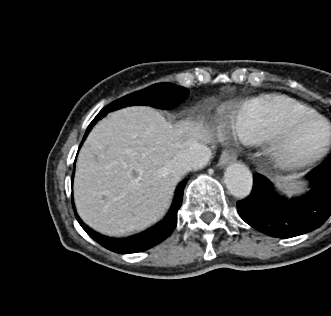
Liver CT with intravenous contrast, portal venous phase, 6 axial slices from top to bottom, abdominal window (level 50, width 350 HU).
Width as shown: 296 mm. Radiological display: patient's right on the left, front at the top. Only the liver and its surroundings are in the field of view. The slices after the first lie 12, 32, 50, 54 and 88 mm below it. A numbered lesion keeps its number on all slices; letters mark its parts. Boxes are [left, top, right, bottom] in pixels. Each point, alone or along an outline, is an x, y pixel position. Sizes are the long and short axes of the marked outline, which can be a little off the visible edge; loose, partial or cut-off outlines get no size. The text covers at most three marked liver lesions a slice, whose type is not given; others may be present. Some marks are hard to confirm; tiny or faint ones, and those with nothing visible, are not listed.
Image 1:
Three marked liver lesions are seen on this slice. (1) 7 mm hypoattenuating lesion in the right liver lobe, within [131, 171, 138, 177]. (2) 4 mm hypoattenuating lesion in the right hepatic lobe, within [102, 196, 105, 199]. (3) Hypoattenuating focal lesion, 4 mm, in the right liver lobe, within [95, 156, 97, 159]. At this size, all are too small to characterize.
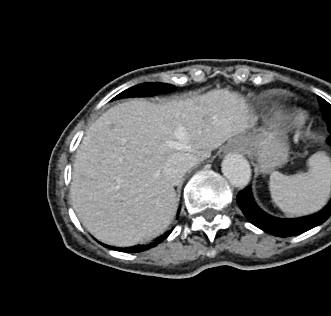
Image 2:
At least two marked liver lesions are seen on this slice. (4) 5 mm hypoattenuating focal lesion in the right liver lobe, within [110, 124, 114, 128]. (5) Hypoattenuating focal lesion, 4 mm, in the right liver lobe, within [80, 175, 84, 178]. At this size, both are too small to characterize.
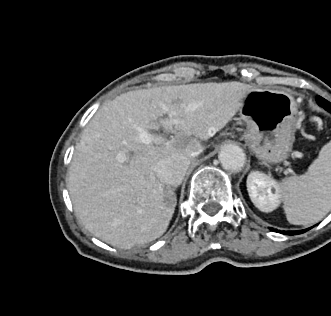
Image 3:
This slice shows three marked liver lesions. (6) Hypoattenuating lesion, in the liver, at (181, 141). This slice passes near its upper end. (7) Hypoattenuating focal lesion in the liver, subcapsular, at (169, 200). (8) Hyperattenuating lesion, 6 mm, in the liver, subcapsular, within [209, 129, 214, 134]. Lesion 8 is too small to characterize. Lesion 6 is hypoattenuating to the liver parenchyma by about 30 HU (70 versus 100 HU).
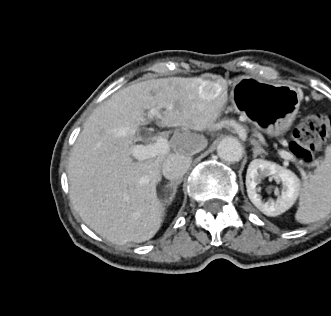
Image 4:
Five focal liver lesions are marked on this slice. (6) Hypoattenuating mass lesion, 33 x 20 mm, in the liver, within [169, 133, 205, 154]. (9) Faintly hyperattenuating lesion, in the left hepatic lobe, at (207, 90). (10) Hypoattenuating lesion in the left lobe, at (209, 78). Lesion 6 is hypoattenuating to the liver parenchyma by about 25 HU (75 versus 100 HU).
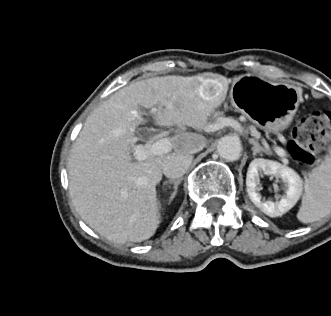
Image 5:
This slice shows at least three marked liver lesions. (6) 28 x 18 mm ovoid hypoattenuating focal lesion in the liver, within [172, 133, 202, 152]. (9) Almost isoattenuating focal lesion in the left lobe, at (208, 90). (10) Slightly hypoattenuating focal lesion in the left liver lobe, subcapsular, at (210, 76). Lesion 6 measures about 75 HU against about 95 HU in the liver around it.
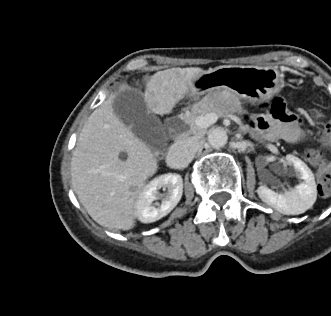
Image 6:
Two marked liver lesions are seen on this slice. (11) Hypoattenuating lesion, 9 mm, in the right lobe, within [118, 151, 127, 160]. (12) Hypoattenuating focal lesion in the right lobe, at (131, 188).
Summary: More than 15 liver lesions are marked in the scan in both lobes. The largest has a longest axial diameter of 33 mm over all slices, spans 42 mm from top to bottom and holds about 10 mL.